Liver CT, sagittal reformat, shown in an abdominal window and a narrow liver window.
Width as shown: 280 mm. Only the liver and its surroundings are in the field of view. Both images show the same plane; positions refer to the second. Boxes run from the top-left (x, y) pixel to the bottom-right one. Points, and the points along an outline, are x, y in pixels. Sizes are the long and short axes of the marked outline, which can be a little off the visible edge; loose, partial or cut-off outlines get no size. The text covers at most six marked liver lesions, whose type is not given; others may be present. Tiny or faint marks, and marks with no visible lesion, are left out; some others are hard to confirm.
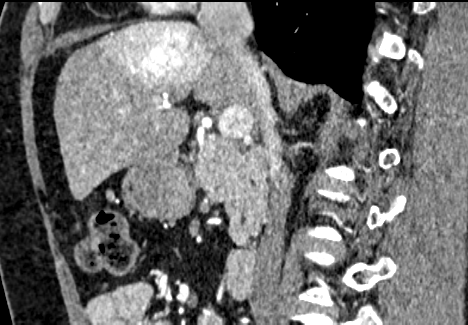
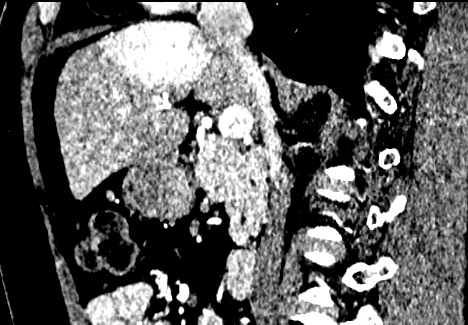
FINDINGS: Oval hyperattenuating lesion mostly in the left hepatic lobe, subcapsular, about 67 by 36 mm. It measures about 185 HU against about 95 HU in the liver around it. It is heterogeneous. Location on the image: (101, 22) to (212, 81).
Conclusion: Oval hyperattenuating lesion mostly in the left hepatic lobe, 6.7 cm on this plane.